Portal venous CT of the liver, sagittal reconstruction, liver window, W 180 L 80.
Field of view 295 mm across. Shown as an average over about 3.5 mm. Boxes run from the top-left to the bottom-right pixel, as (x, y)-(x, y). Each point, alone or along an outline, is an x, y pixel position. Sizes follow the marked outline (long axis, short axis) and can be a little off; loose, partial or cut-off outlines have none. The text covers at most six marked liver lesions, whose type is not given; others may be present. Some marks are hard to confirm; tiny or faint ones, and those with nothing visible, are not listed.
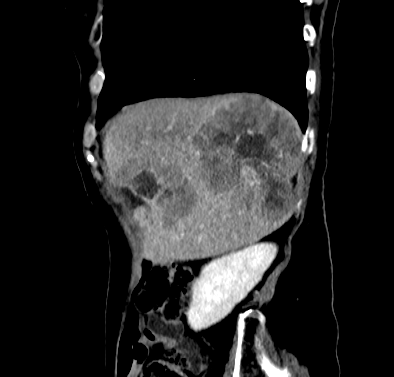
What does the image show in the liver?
This plane shows two marked liver lesions. (1) Large hypoattenuating lesion, in the right liver lobe, at (242, 149). (2) Large hypoattenuating mass in the right hepatic lobe, at (174, 196).
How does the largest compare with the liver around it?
Lesion 1 is hypoattenuating to the liver parenchyma by about 25 HU (60 versus 85 HU). It enhances only in part, measuring from about 30 to 85 HU.